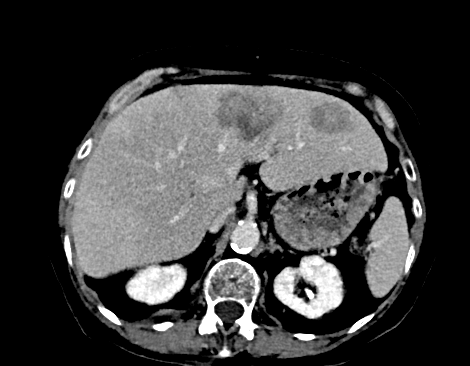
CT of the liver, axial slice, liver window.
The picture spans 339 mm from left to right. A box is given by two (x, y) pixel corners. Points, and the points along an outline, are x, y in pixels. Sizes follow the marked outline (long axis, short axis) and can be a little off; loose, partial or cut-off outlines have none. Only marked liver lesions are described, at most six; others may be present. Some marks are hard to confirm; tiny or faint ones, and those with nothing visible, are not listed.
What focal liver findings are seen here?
Two marked liver lesions are seen on this slice. (1) 4.7 x 3.8 cm hypoattenuating lesion in the left liver lobe, outline (231, 89) (245, 90) (256, 96) (268, 97) (278, 107) (280, 111) (279, 115) (266, 138) (256, 138) (251, 141) (246, 141) (241, 139) (234, 129) (222, 127) (218, 123) (216, 114) (219, 106) (219, 98) (224, 92). (2) Oval hypoattenuating lesion, 3.2 x 2.2 cm, in the left hepatic lobe, outline (323, 102) (328, 103) (336, 109) (346, 111) (349, 114) (352, 123) (351, 128) (345, 131) (333, 133) (319, 131) (314, 128) (310, 122) (311, 111) (315, 106).
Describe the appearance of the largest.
Lesion 1 is hypoattenuating to the liver parenchyma by about 30 HU (75 versus 105 HU).